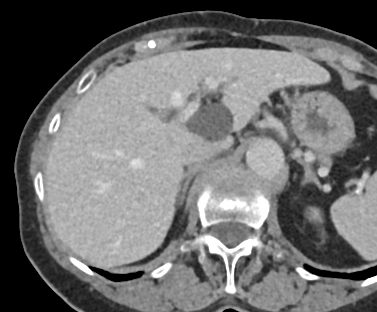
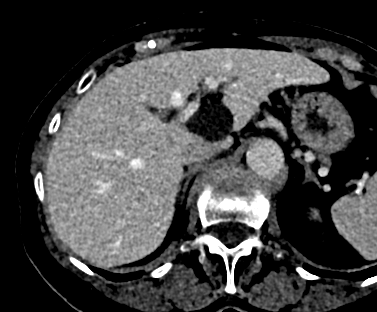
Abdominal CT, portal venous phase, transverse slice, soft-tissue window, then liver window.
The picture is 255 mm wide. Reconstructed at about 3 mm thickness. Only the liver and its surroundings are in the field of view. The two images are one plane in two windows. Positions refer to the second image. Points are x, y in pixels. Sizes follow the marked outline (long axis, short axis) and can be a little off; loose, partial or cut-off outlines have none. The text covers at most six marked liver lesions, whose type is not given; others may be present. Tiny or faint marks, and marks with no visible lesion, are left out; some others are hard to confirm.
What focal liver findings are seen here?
Hypoattenuating lesion in the liver, about 31 by 25 mm.
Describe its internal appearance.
Its attenuation is about 15 HU; the adjacent liver is about 110 HU. It is well defined.